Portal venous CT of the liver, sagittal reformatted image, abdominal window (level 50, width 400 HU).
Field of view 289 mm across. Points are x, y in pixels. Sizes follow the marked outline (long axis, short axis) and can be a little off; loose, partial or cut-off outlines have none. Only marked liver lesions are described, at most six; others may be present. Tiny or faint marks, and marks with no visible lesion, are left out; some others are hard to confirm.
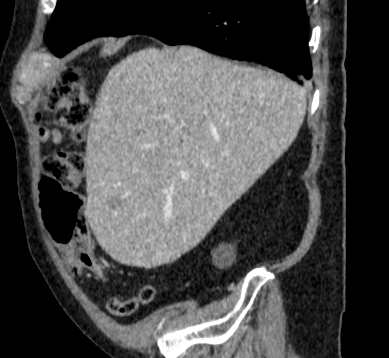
On this image: A rounded hypoattenuating lesion is seen in the right liver lobe, toward the front; it measures about 1.0 x 0.8 cm on this plane. It is hypoattenuating to the liver parenchyma by about 35 HU (70 versus 105 HU). Position: (114, 202).
Impression: Rounded hypoattenuating lesion in the right liver lobe, up to 1.0 cm here.